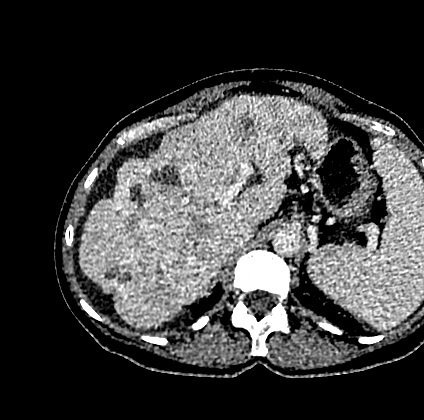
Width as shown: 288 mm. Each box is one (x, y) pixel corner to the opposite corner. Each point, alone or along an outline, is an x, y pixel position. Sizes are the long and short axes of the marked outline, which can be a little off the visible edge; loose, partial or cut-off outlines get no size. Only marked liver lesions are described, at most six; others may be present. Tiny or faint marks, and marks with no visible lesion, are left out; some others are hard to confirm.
Portal venous liver CT, transverse slice, narrow liver window (level 70, width 150 HU).
FINDINGS: This slice shows three marked liver lesions. (1) Hypoattenuating lesion, mainly in the right lobe, at (163, 180). (2) Hypoattenuating lesion, in the left lobe, at (247, 130). (3) 1.7 x 0.9 cm poorly enhancing, hypoattenuating lesion in the right hepatic lobe, outline 117,268 128,272 130,275 129,280 120,282 106,276 109,271. Lesion 1's attenuation is about 55 HU; the adjacent liver is about 95 HU. It enhances only in part, measuring from about 25 to 100 HU. It may consist of adjoining lesions.
Summary: Three liver lesions in both lobes on this slice. All are hypoattenuating to the liver.